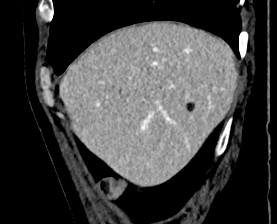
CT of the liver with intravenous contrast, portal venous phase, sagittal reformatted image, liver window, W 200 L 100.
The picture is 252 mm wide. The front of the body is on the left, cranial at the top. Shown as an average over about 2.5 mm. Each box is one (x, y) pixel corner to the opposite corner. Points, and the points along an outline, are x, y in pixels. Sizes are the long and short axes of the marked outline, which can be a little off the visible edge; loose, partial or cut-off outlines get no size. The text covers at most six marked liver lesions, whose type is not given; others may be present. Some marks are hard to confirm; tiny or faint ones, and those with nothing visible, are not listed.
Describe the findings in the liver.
Hypoattenuating focal lesion in the right lobe, posteriorly, about 0.9 cm. It is too small to characterize.
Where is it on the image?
Its outline runs through 188,102 194,103 194,107 191,111 189,111 186,107.